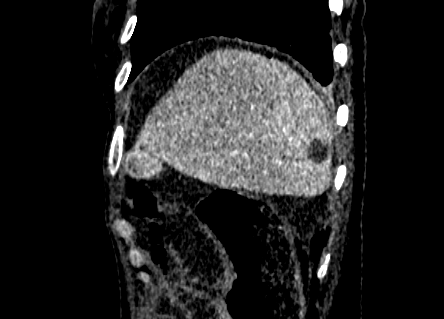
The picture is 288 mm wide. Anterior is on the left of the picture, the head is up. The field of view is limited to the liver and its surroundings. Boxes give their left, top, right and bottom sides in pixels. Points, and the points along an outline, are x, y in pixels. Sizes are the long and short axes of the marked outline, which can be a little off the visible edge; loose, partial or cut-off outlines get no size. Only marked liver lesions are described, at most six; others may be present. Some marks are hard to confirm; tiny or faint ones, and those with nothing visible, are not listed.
CT of the liver, portal venous phase, sagittal reformat, liver window.
- Findings: There is a rounded hypoattenuating, poorly enhancing lesion in the right hepatic lobe, toward the back, measuring about 1.6 x 1.4 cm.
- Appearance: Its attenuation is about 45 HU; the adjacent liver is about 120 HU. It is well circumscribed.
- Position: left=307, top=139, right=328, bottom=162.
- Impression: Rounded hypoattenuating, poorly enhancing lesion, 1.6 cm, in the right hepatic lobe.